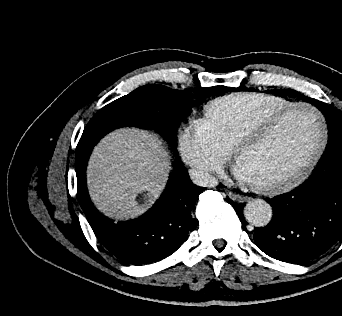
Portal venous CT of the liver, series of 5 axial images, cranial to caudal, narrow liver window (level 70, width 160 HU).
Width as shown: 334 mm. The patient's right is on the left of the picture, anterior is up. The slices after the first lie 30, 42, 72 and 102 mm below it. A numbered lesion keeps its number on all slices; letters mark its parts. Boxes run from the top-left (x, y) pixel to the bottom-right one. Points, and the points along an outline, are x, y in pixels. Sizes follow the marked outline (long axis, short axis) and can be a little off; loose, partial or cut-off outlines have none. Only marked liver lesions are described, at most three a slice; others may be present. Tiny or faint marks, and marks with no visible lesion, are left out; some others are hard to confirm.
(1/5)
(1) Hypoattenuating, poorly enhancing focal lesion in the right lobe, about 17 x 16 mm. Its attenuation is about 40 HU; the adjacent liver is about 80 HU. Position: (136, 191) to (152, 206).
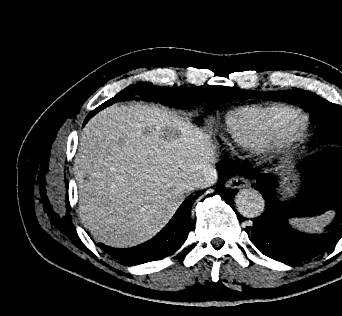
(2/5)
This slice shows three marked liver lesions. (2) 20 x 16 mm hypoattenuating lesion in the liver, within (161, 125) to (180, 141). (3) Hypoattenuating lesion in the liver, at (147, 131). (4) Hypoattenuating lesion, 7 mm, in the right lobe, within (83, 175) to (89, 180). Lesion 4 is too small to characterize. Lesion 2 measures about 75 HU against about 95 HU in the liver around it.
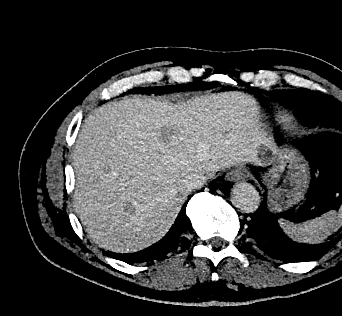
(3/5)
At least three marked liver lesions are seen on this slice. (5) Hypoattenuating, poorly enhancing focal lesion, 19 x 16 mm, in the left hepatic lobe, within (257, 145) to (272, 163). (2) Rounded hypoattenuating lesion, 19 x 16 mm, in the liver, within (160, 126) to (177, 142). (6) Hypoattenuating focal lesion, 12 x 10 mm, in the right liver lobe, within (124, 203) to (134, 213). Lesion 5 is hypoattenuating to the liver parenchyma by about 35 HU (50 versus 85 HU).
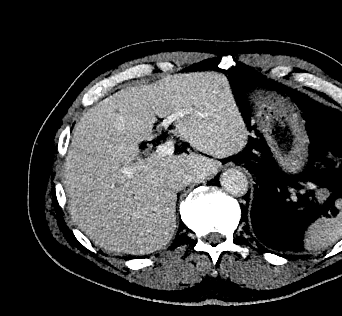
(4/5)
(7) This slice shows a hypoattenuating lesion in the right hepatic lobe, about 3 mm. At this size it is too small to characterize. Position: (116, 184) to (118, 186).
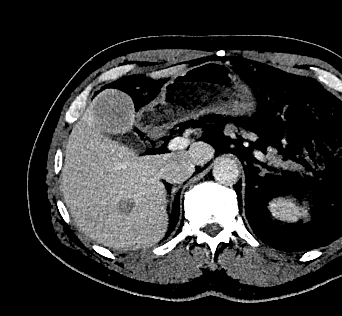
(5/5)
Two focal liver lesions are marked on this slice. (8) Rounded slightly hypoattenuating lesion, 42 x 38 mm, mostly in the right hepatic lobe, abutting the liver capsule, within (92, 93) to (132, 129). (9) Rounded hypoattenuating lesion, in the right hepatic lobe, at (125, 206). It is larger on the slices below. Lesion 8 measures about 65 HU against about 75 HU in the liver around it.
Impression: More than 15 liver lesions are marked in the scan in both lobes. The largest by volume is 4.0 x 3.7 x 3.0 cm in extent (transverse x anteroposterior x craniocaudal), about 23 mL.